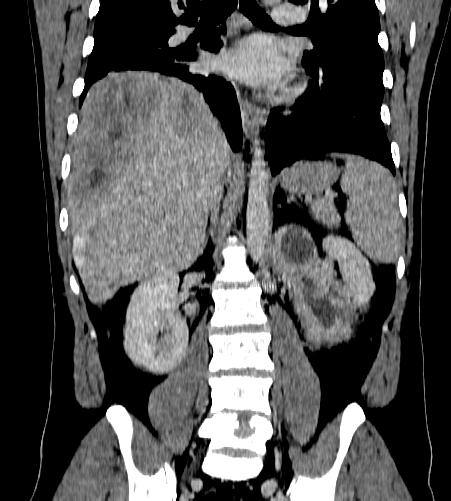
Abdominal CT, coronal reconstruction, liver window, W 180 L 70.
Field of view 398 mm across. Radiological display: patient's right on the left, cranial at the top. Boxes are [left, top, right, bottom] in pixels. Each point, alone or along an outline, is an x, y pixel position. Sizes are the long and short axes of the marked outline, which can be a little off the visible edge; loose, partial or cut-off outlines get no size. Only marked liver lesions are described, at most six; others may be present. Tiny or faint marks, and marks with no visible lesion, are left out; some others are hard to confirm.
One marked liver lesion appears as two separate parts on this plane. (1a) Large hypoattenuating part, in the right lobe, at (119, 114). (1b) Mildly hypoattenuating part in the liver, at (193, 114). Part 1a is hypoattenuating to the liver parenchyma by about 20 HU (60 versus 80 HU).